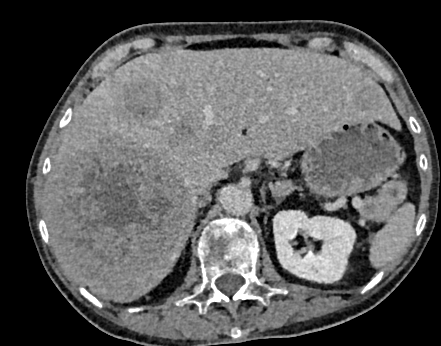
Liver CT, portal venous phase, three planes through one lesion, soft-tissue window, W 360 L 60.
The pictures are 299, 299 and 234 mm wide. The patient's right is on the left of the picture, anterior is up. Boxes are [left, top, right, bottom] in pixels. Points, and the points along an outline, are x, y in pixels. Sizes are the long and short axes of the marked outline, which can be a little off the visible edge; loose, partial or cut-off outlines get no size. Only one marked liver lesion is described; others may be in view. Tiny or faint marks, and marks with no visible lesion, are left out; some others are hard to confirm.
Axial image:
A rounded faintly hypoattenuating lesion is seen in the left lobe; it measures about 20 by 17 mm on this slice. It is hypoattenuating to the liver parenchyma by about 15 HU (75 versus 90 HU). It lies within [353, 86, 381, 110].
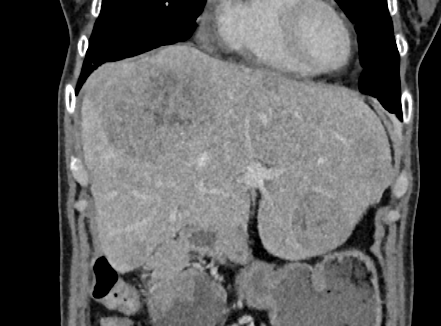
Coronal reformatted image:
Location on the image: (367, 148).
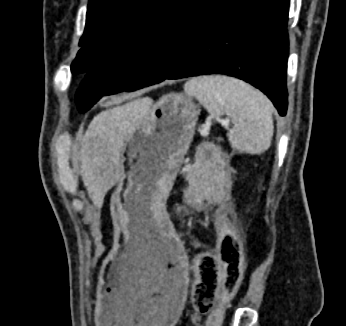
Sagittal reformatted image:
35 by 16 mm overall. Location on the image: [87, 136, 117, 185].
Impression: Rounded faintly hypoattenuating lesion in the left lobe.